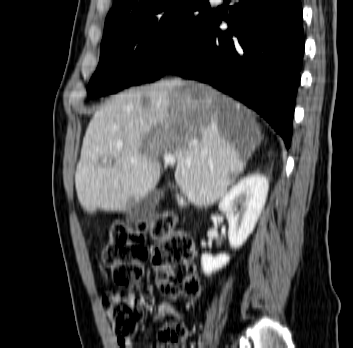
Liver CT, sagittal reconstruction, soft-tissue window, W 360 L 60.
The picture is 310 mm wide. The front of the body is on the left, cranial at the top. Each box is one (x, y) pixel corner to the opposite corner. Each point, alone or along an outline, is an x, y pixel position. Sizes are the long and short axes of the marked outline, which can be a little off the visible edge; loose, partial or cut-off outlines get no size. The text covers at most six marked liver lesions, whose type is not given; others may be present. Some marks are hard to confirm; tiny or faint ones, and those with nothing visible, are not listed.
On this image: This plane shows at least four marked areas, which belong to at least three liver lesions. (1a) Hypoattenuating part, 103 x 52 mm overall, mainly in the right lobe, outline 178,86 201,88 212,100 227,100 247,111 255,134 249,150 243,153 221,136 217,114 213,113 209,124 201,127 196,139 184,147 161,150 151,159 141,153 142,137 151,125 166,119 170,91. (1b) Hypoattenuating part, 17 x 13 mm, in the liver, within (96, 154) to (115, 167). (2) 12 x 10 mm oval hypoattenuating lesion in the liver, within (141, 94) to (150, 107). (3) Hypoattenuating lesion, 8 x 5 mm, in the liver, within (127, 197) to (133, 204). Part 1a's attenuation is about 60 HU; the adjacent liver is about 125 HU. Its outline is notched, as when neighboring lesions touch.
Summary: Multiple liver lesions, up to 10.3 cm here. All are hypoattenuating to the liver.